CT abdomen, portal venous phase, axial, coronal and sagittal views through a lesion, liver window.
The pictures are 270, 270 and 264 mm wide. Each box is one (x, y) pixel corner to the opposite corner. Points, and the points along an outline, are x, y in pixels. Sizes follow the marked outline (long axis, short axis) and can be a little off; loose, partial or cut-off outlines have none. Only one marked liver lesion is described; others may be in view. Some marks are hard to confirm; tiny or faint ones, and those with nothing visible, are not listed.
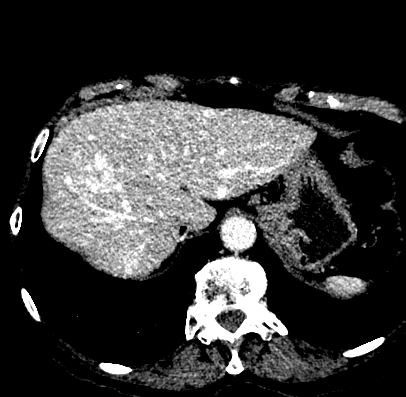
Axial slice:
Hyperattenuating lesion in the right hepatic lobe. It is hyperattenuating to the liver parenchyma by about 30 HU (150 versus 120 HU). Location on the image: (101, 177).
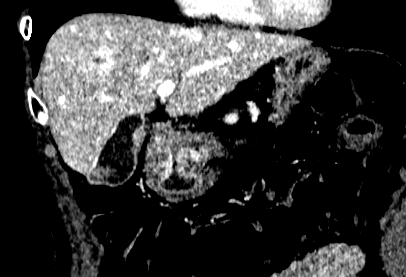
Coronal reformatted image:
18 by 16 mm. It lies within (90, 45) to (112, 71).
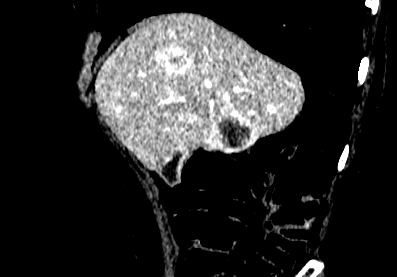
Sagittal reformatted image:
22 by 18 mm. It lies within (159, 45) to (190, 71).
Conclusion: Hyperattenuating lesion in the right hepatic lobe.